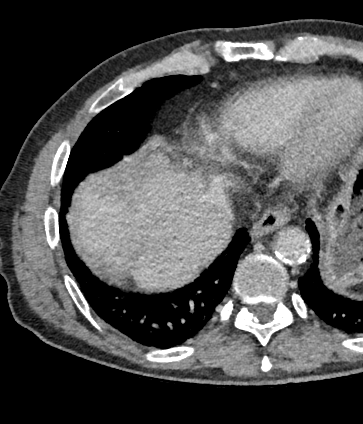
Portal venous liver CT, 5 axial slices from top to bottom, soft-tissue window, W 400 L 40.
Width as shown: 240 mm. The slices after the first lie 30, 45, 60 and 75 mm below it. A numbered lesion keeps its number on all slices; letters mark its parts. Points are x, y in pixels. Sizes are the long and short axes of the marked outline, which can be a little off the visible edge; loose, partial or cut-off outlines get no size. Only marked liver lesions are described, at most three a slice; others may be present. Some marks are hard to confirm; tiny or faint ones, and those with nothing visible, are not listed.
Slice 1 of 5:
No liver lesion is outlined on this slice. The liver measures about 105 HU.
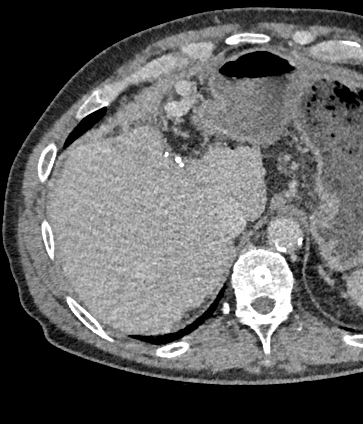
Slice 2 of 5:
No focal liver lesion is marked on this slice. The liver measures about 95 HU.
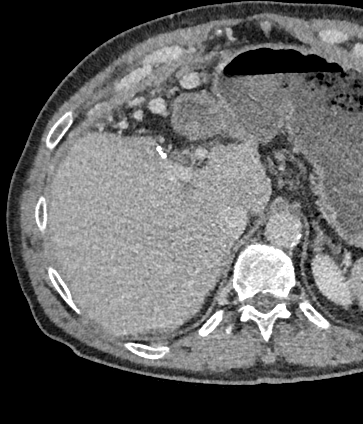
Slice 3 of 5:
No liver lesion is outlined on this slice. The liver measures about 95 HU.
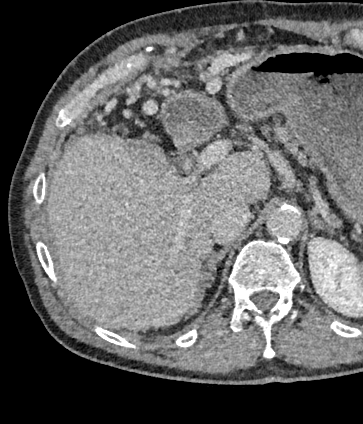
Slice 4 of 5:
No liver lesion is outlined on this slice. The liver measures about 95 HU.
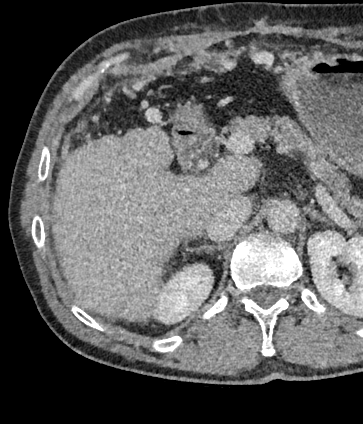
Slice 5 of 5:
No liver lesion is outlined on this slice. Liver attenuation is about 95 HU.
Summary: No focal liver lesion is marked in this scan.